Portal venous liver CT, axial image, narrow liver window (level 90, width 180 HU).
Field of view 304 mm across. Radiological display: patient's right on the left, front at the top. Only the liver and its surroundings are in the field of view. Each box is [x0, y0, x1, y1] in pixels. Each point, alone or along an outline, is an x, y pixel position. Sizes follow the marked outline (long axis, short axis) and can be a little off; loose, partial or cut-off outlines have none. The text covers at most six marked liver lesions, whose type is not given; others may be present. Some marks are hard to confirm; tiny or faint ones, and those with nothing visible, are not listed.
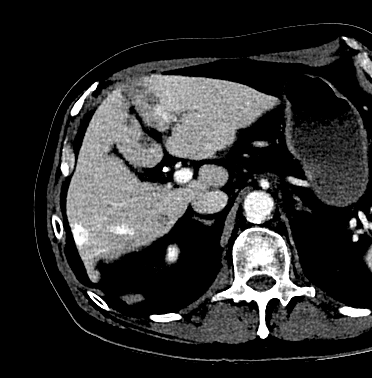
{"findings": "Five focal liver lesions are marked on this slice. (1) Lobulated hypoattenuating lesion, mainly in the right lobe, at (138, 93). (2) 1.5 x 1.0 cm oval hyperattenuating lesion in the right lobe, subcapsular, within [73, 226, 85, 243]. (3) 1.0 x 0.9 cm round hypoattenuating lesion in the right lobe, within [158, 214, 169, 225]. (4) Hypoattenuating lesion, in the right liver lobe, at (145, 142). (5) Hypoattenuating lesion, in the right hepatic lobe, anteriorly, at (128, 122).", "appearance": "Lesion 1 measures about 85 HU against about 115 HU in the liver around it. It may consist of adjoining lesions.", "impression": "Five liver lesions in the right lobe on this slice."}